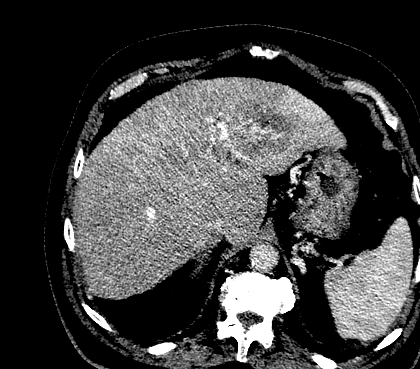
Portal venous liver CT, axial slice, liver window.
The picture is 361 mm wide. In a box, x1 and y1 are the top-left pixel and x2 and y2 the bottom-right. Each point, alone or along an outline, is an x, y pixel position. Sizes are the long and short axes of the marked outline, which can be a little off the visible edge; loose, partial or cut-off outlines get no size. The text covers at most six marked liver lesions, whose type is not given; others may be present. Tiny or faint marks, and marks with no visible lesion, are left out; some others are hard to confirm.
Findings: Slightly hypoattenuating lesion in the left liver lobe. Its attenuation is about 75 HU; the adjacent liver is about 90 HU. Position: (259, 129).
Impression: Slightly hypoattenuating lesion in the left liver lobe on this slice.